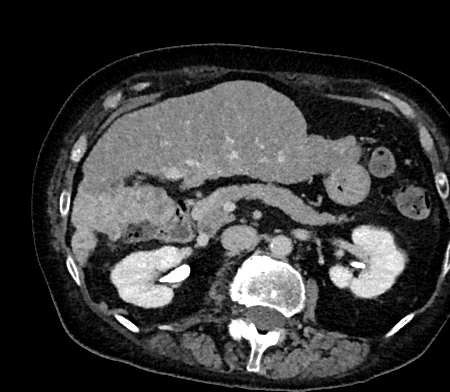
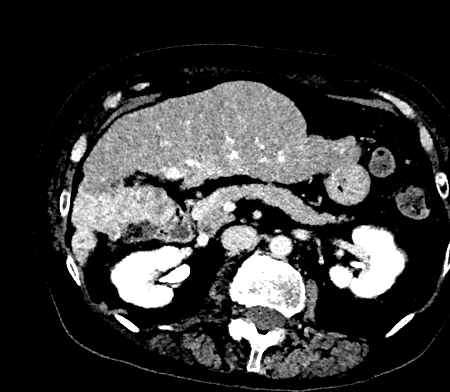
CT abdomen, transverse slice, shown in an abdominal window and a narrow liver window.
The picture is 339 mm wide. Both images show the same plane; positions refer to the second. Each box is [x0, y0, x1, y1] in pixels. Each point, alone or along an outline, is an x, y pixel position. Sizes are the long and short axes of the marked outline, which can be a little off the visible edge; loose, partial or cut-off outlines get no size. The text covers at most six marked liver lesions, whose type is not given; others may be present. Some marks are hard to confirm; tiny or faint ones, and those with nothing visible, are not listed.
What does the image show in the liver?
This slice shows a slightly hyperattenuating lesion in the right hepatic lobe.
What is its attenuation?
It measures about 90 HU against about 80 HU in the liver around it.
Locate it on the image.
Location on the image: (158, 210).